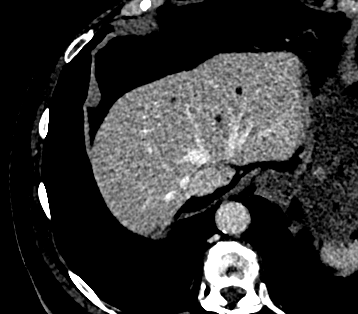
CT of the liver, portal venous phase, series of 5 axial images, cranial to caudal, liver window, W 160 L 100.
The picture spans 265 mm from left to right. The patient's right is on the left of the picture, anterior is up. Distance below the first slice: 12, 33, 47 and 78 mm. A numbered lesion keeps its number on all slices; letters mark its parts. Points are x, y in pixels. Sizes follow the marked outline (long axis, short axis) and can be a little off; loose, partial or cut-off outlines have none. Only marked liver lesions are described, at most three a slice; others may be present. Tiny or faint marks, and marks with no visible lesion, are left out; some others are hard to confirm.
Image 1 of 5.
Three marked liver lesions are seen on this slice. (1) Hypoattenuating focal lesion, 0.6 cm, in the left liver lobe, at (238, 90). (2) 0.5 cm hypoattenuating lesion in the left lobe, at (218, 118). (3) 0.4 cm hypoattenuating focal lesion in the liver, at (173, 99). At this size, all are too small to characterize.
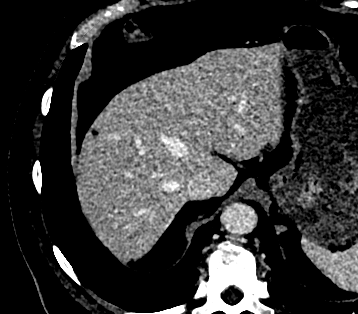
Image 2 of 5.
(4) Hypoattenuating lesion in the right hepatic lobe, about 0.6 cm. At this size it is too small to characterize. It lies at (94, 132).
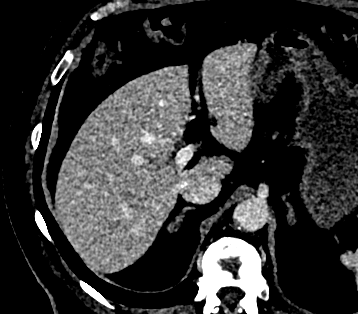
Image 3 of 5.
(5) A hypoattenuating focal lesion is seen in the left hepatic lobe, abutting the liver capsule; it measures about 0.8 cm on this slice. At this size it is too small to characterize. It lies at (213, 120).
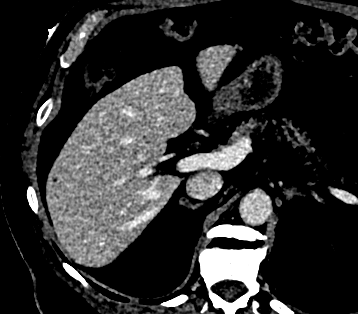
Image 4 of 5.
(6) There is a hypoattenuating lesion in the right liver lobe, measuring about 0.3 cm. It is too small to characterize. Position: (54, 179).
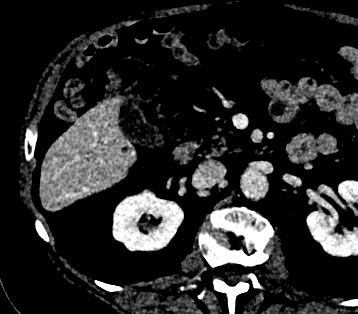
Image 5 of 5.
(7) A hypoattenuating lesion is seen in the right hepatic lobe; it measures about 0.6 cm on this slice. At this size it is too small to characterize. It lies at (125, 149).
Conclusion: Seven marked liver lesions are seen on these slices in both lobes.